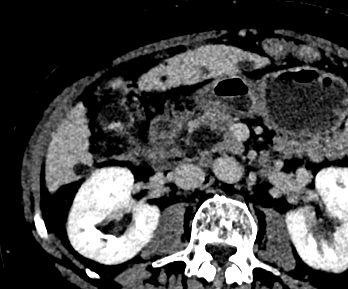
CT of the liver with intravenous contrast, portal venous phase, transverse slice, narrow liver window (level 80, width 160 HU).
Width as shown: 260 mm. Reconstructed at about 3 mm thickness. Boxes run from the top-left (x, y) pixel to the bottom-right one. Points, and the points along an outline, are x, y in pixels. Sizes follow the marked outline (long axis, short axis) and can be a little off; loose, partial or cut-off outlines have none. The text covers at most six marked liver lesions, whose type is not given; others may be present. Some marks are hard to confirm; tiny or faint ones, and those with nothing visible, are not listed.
Findings: Four marked liver lesions are seen on this slice. (1) Hypoattenuating lesion, 1.2 x 1.0 cm, in the right lobe, outline 78,163 81,163 88,167 88,170 85,174 77,175 75,173 73,168. (2) 1.2 x 0.8 cm oval hypoattenuating lesion in the left liver lobe, subcapsular, outline 240,61 251,62 253,67 248,71 242,71 239,69. (3) 0.7 cm hypoattenuating lesion in the left liver lobe, outline 203,67 208,70 207,74 202,74 201,68. (4) 0.6 cm hypoattenuating focal lesion in the liver, within (160, 75) to (167, 82). Lesion 4 is too small to characterize. Lesion 1's attenuation is about 15 HU; the adjacent liver is about 95 HU. Its margin is well defined.
IMPRESSION: Multiple liver lesions in both lobes, up to 1.2 cm here. All are hypoattenuating to the liver.